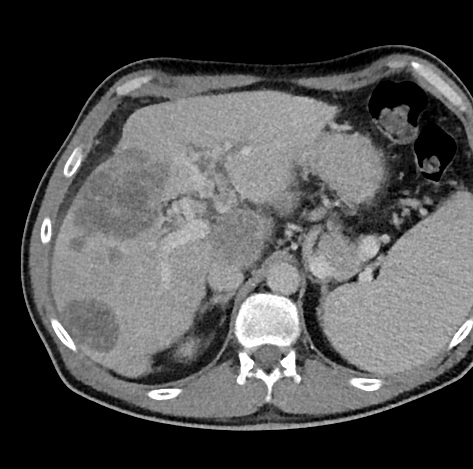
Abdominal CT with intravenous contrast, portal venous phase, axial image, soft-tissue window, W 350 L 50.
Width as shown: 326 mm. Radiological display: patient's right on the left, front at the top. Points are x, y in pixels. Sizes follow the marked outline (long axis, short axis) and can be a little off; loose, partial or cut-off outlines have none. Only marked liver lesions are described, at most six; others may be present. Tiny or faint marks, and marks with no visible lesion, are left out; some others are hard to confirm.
Description: There are four marked areas on this slice; they are parts of two liver lesions. (1a) Hypoattenuating, poorly enhancing part, 88 by 54 mm, mostly in the right hepatic lobe, at (121, 200). (2) Hypoattenuating lesion, 45 by 32 mm, in the right hepatic lobe, at (92, 323). (1b) 38 by 36 mm rounded hypoattenuating part in the liver, at (234, 237). (1c) Hypoattenuating part, 8 mm, in the right lobe, at (114, 254). Part 1a is hypoattenuating to the liver parenchyma by about 45 HU (40 versus 85 HU).
Summary: Multiple liver lesions, up to 8.8 cm here. All are hypoattenuating to the liver.